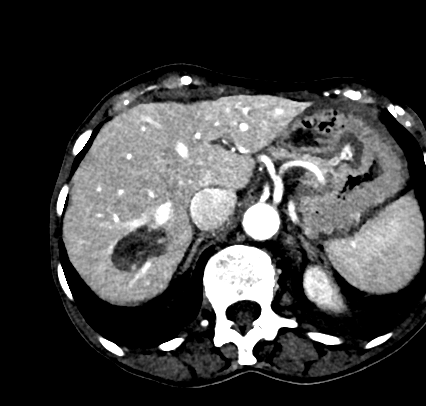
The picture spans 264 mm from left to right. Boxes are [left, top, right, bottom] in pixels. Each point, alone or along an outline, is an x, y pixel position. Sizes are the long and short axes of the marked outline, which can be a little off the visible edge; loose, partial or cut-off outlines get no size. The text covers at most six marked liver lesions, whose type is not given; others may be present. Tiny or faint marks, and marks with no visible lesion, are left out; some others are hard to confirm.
Abdominal CT, axial image, narrow liver window (level 100, width 150 HU).
A hypoattenuating lesion is seen in the right hepatic lobe; it measures about 37 x 22 mm on this slice. It is hypoattenuating to the liver parenchyma by about 70 HU (55 versus 125 HU). Its margin is well defined. Location on the image: [111, 227, 166, 271].